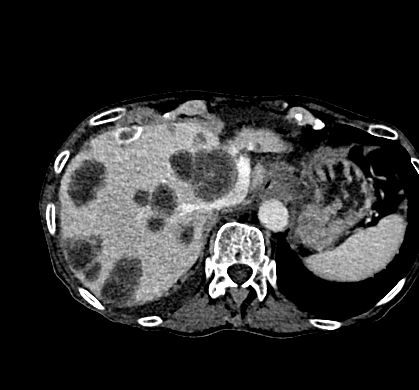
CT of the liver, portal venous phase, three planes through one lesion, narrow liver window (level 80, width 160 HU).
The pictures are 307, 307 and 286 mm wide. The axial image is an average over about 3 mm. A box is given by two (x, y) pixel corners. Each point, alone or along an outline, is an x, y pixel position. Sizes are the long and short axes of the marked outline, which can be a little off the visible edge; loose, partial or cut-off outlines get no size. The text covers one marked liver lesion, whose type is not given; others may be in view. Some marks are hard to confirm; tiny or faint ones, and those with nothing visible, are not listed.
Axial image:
A hypoattenuating, poorly enhancing mass is seen in the liver; it measures about 51 by 40 mm on this slice. It measures about 50 HU against about 110 HU in the liver around it. Its outline runs through (198, 134) (202, 134) (204, 136) (204, 145) (206, 147) (220, 148) (226, 151) (233, 158) (236, 167) (237, 176) (231, 190) (225, 195) (212, 201) (205, 201) (196, 197) (191, 187) (175, 174) (170, 163) (170, 158) (174, 153) (180, 150) (192, 151) (195, 148) (195, 138).
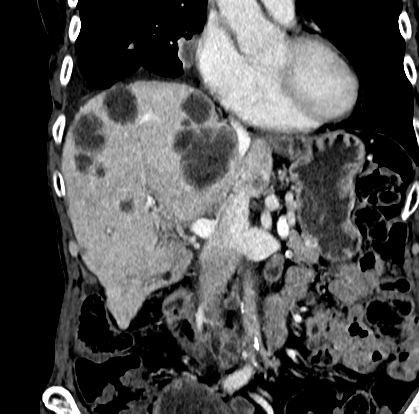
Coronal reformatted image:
73 by 47 mm. Outline: (193, 91) (199, 91) (204, 94) (211, 102) (211, 121) (213, 123) (225, 124) (232, 128) (236, 135) (236, 151) (229, 162) (228, 171) (216, 182) (203, 189) (196, 189) (185, 181) (181, 167) (181, 158) (173, 146) (176, 134) (181, 129) (183, 118) (181, 104).
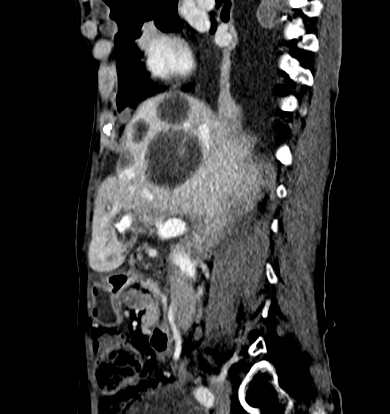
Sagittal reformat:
71 by 51 mm overall. Its edge follows (169, 93) (179, 93) (188, 98) (189, 111) (182, 127) (196, 135) (201, 147) (199, 167) (190, 178) (173, 189) (154, 185) (148, 181) (145, 174) (146, 145) (132, 138) (132, 126) (136, 120) (144, 120) (148, 124) (150, 134) (161, 129) (163, 123) (157, 115) (157, 102).
IMPRESSION: The lesion is 5.0 x 5.2 x 7.2 cm in extent (transverse x anteroposterior x craniocaudal), about 59 mL.